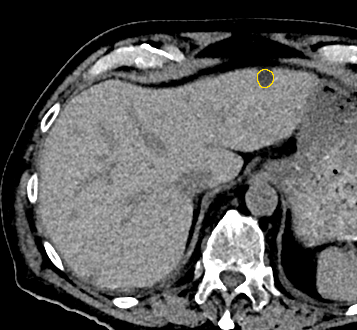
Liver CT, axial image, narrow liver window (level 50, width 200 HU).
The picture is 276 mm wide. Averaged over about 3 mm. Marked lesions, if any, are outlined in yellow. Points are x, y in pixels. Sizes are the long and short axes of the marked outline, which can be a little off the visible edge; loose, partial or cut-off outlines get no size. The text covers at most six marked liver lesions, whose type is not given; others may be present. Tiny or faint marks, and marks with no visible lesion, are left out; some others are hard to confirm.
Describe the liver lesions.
This slice shows a round hypoattenuating lesion in the left liver lobe, abutting the liver capsule, about 13 by 12 mm.
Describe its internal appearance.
It measures about 5 HU against about 65 HU in the liver around it. Its margin is well defined.